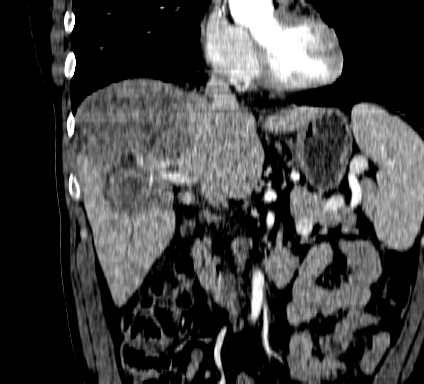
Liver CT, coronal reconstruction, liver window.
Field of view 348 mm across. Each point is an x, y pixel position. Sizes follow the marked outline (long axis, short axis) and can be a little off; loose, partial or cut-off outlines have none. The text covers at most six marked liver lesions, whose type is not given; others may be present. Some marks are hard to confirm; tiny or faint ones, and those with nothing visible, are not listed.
- Findings: There is a large hypoattenuating mass lesion in the right hepatic lobe.
- Appearance: It is hypoattenuating to the liver parenchyma by about 25 HU (70 versus 95 HU). It could be a cluster of lesions or two adjacent lesions that have merged.
- Position: (159, 131).
- Impression: Large hypoattenuating mass lesion in the right hepatic lobe on this plane.